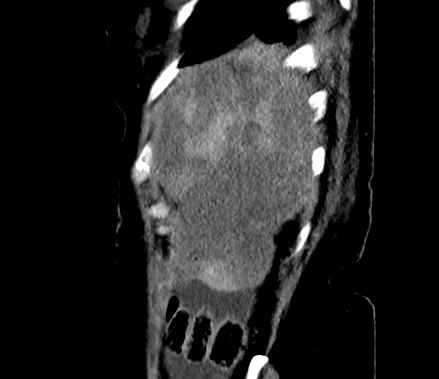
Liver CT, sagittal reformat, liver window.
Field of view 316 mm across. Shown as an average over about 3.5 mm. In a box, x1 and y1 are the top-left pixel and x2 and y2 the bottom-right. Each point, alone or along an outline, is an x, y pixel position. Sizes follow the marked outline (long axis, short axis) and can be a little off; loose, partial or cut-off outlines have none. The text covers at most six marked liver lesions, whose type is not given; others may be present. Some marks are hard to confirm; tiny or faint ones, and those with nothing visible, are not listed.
Description: There is a large hypoattenuating mass lesion in the right hepatic lobe. It is hypoattenuating to the liver parenchyma by about 20 HU (30 versus 50 HU). Its outline is notched, as when neighboring lesions touch. Location on the image: (236, 205).
IMPRESSION: Large hypoattenuating mass lesion in the right hepatic lobe.